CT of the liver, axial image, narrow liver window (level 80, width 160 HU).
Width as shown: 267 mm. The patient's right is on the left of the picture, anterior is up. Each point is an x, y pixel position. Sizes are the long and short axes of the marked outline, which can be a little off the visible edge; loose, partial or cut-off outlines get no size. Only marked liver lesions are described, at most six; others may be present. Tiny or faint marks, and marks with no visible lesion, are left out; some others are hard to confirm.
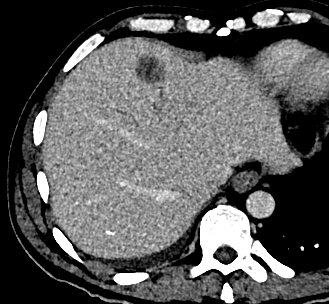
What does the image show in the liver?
There is a hypoattenuating focal lesion in the liver, measuring about 2.6 x 2.1 cm.
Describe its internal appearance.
It measures about 50 HU against about 95 HU in the liver around it.